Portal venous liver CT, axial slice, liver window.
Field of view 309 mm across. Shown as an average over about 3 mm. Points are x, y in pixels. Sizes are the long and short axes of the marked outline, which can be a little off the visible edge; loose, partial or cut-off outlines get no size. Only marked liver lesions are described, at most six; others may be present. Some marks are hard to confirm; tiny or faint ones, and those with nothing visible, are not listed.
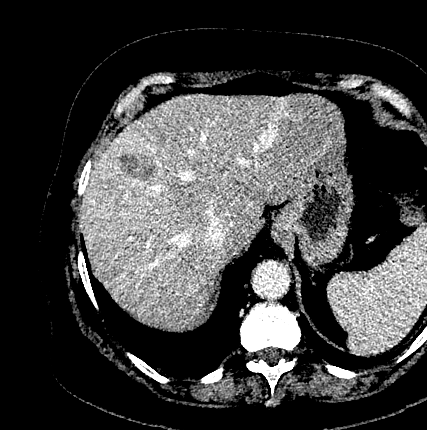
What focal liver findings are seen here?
Ovoid hypoattenuating lesion mostly in the right hepatic lobe, about 2.8 x 1.9 cm.
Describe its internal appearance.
It is hypoattenuating to the liver parenchyma by about 30 HU (55 versus 85 HU).